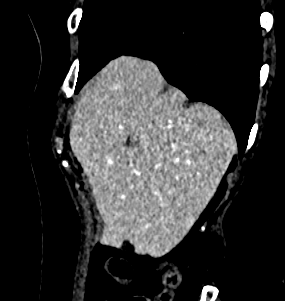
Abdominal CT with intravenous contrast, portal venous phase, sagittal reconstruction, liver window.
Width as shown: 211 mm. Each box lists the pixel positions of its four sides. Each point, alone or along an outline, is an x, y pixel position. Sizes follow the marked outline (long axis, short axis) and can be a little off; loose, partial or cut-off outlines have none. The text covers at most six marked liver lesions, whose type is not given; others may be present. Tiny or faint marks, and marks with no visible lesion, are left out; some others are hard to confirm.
- Findings: Two marked liver lesions are seen on this plane. (1) Hypoattenuating focal lesion in the right hepatic lobe, at (130, 142). (2) 1.2 x 0.9 cm oval hypoattenuating focal lesion in the right hepatic lobe, outline (124, 240) (128, 240) (131, 243) (133, 246) (133, 249) (131, 250) (133, 251) (133, 253) (124, 253) (124, 251) (122, 250) (124, 246).
- Appearance: Lesion 1 measures about 90 HU against about 125 HU in the liver around it.
- Impression: Multiple liver lesions in the right lobe.